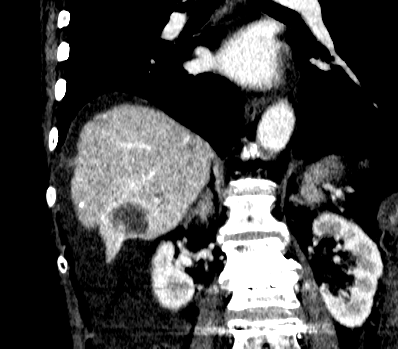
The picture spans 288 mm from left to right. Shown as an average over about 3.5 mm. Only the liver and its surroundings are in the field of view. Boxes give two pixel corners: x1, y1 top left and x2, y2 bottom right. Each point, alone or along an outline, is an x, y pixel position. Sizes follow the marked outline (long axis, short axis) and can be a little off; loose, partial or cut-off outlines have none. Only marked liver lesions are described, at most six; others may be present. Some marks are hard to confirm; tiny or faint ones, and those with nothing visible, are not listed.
CT abdomen, portal venous phase, coronal reformat, liver window.
FINDINGS: Hypoattenuating, poorly enhancing lesion in the right lobe, about 29 x 23 mm. Its attenuation is about 50 HU; the adjacent liver is about 120 HU. It lies within x1=111 y1=202 x2=147 y2=234.
Conclusion: Hypoattenuating, poorly enhancing lesion in the right lobe, 2.9 cm on this plane.